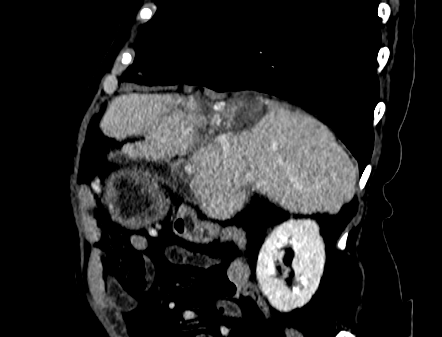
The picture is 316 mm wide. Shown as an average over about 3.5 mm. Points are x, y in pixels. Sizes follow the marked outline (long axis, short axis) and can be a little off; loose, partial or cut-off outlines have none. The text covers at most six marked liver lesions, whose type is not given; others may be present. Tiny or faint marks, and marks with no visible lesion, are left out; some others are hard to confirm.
Liver CT with intravenous contrast, portal venous phase, sagittal reformatted image, liver window.
There is a hypoattenuating, poorly enhancing lesion in the right hepatic lobe, measuring about 3.3 x 2.4 cm. It measures about 50 HU against about 90 HU in the liver around it.